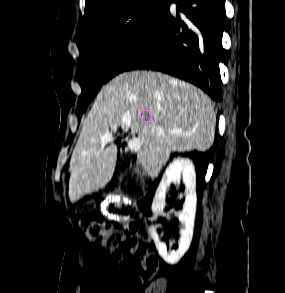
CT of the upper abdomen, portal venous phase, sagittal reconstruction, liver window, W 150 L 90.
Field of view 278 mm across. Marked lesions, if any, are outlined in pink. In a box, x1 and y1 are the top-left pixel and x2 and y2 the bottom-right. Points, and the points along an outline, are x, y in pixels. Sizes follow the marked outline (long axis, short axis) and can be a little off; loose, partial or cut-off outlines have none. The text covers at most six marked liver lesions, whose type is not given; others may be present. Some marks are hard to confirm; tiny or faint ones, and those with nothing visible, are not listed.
Hypoattenuating lesion in the right lobe, about 11 by 10 mm. It is hypoattenuating to the liver parenchyma by about 25 HU (85 versus 110 HU).